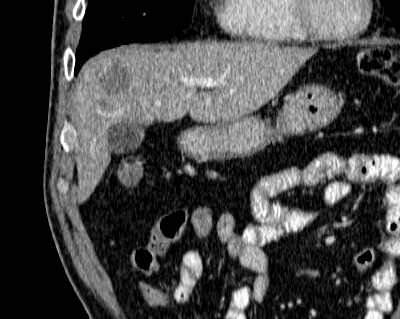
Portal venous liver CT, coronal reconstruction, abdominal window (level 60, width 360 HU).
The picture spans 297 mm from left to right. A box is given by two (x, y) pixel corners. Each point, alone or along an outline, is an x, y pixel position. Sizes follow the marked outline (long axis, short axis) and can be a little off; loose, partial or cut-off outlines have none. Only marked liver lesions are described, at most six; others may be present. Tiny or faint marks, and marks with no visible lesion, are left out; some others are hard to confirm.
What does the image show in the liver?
A round hypoattenuating, poorly enhancing focal lesion is seen in the right hepatic lobe; it measures about 2.5 x 2.1 cm on this plane.
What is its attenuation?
It measures about 40 HU against about 80 HU in the liver around it.
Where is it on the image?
Its bounding box is (99, 63)-(130, 94).